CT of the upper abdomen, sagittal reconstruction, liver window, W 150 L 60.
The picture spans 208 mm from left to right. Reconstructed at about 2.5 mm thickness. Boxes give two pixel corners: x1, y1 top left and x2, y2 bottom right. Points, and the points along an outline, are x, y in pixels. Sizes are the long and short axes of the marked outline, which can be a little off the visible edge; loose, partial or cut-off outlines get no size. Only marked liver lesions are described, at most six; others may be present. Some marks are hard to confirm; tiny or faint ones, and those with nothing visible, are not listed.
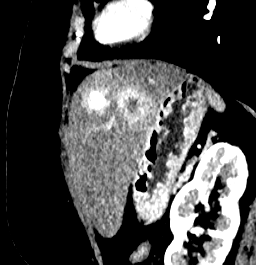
{"findings": "At least two marked liver lesions are seen on this plane. (1) Focal lesion in the liver, at (134, 102). (2) 1.8 x 1.5 cm hyperattenuating lesion in the liver, outline 91,90 105,91 104,95 105,103 102,109 92,109 89,98.", "impression": "Multiple liver lesions."}